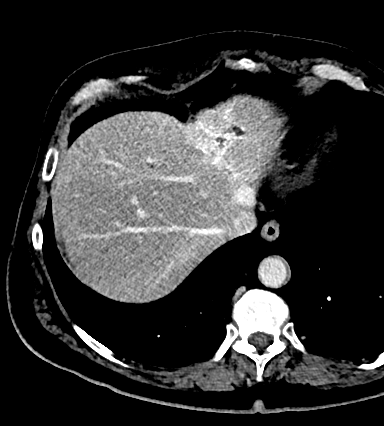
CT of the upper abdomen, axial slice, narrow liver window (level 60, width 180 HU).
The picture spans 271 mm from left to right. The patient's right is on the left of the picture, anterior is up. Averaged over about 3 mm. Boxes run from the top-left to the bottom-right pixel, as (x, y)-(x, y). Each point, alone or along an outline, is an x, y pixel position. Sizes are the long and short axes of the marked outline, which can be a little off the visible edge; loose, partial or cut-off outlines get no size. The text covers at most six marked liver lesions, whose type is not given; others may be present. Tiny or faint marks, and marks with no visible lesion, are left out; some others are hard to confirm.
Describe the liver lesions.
This slice shows a hypoattenuating lesion in the left hepatic lobe, about 0.7 x 0.5 cm. It is too small to characterize.
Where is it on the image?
Its bounding box is (234, 128)-(242, 135).